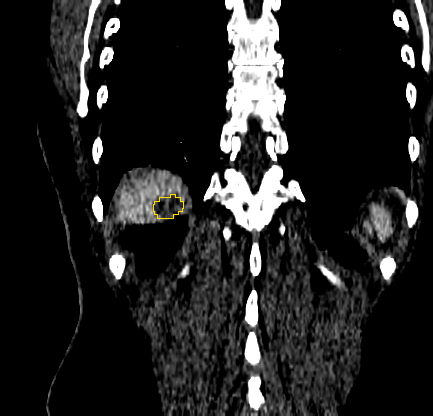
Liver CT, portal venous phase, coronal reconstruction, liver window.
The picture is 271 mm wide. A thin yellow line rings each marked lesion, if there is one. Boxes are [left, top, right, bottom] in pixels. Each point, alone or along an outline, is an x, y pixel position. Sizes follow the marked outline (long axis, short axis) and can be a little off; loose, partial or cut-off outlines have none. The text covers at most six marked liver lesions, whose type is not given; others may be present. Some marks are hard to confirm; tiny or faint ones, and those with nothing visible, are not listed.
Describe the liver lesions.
There is a poorly enhancing, hypoattenuating lesion in the right lobe, measuring about 1.8 x 1.3 cm.
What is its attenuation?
It is hypoattenuating to the liver parenchyma by about 75 HU (45 versus 120 HU).